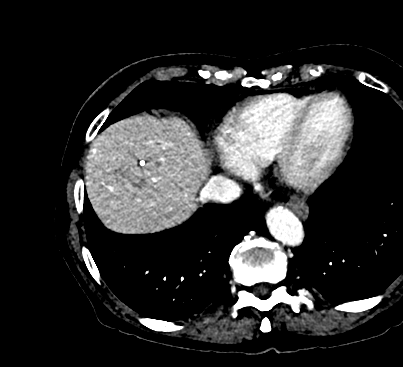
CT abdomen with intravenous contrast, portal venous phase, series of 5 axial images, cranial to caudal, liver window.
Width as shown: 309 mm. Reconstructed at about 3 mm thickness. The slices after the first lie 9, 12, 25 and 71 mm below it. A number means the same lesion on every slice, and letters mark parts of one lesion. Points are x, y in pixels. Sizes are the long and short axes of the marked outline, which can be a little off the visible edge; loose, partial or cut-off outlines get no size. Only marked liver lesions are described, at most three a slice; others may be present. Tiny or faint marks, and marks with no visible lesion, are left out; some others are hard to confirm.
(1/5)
(1) Slightly hypoattenuating focal lesion in the right liver lobe. It is hypoattenuating to the liver parenchyma by about 15 HU (105 versus 120 HU). Location on the image: (138, 180).
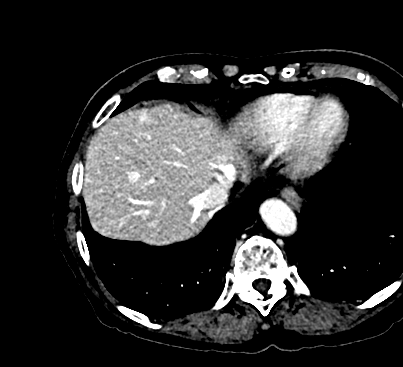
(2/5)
(2) There is a hyperattenuating lesion in the right lobe, measuring about 0.8 cm. At this size it is too small to characterize. Position: (133, 175).
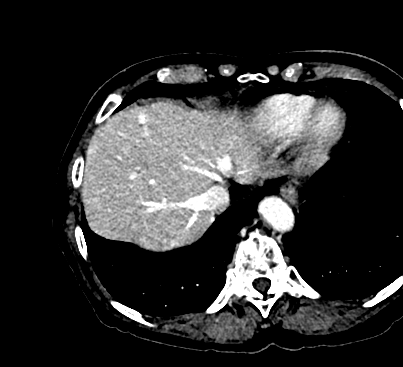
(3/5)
(3) There is a hyperattenuating lesion in the right hepatic lobe, toward the front, measuring about 0.6 cm. At this size it is too small to characterize. Position: (142, 117).
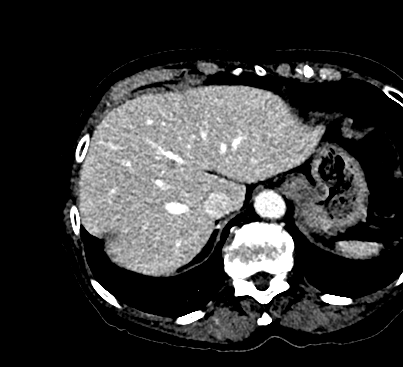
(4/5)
No marked lesion here. Liver attenuation is about 125 HU.
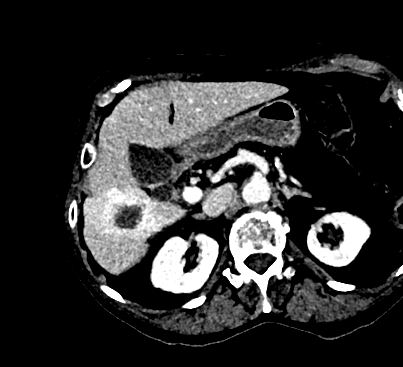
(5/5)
(4) Hypoattenuating lesion in the right hepatic lobe, about 2.4 x 2.1 cm. It enhances only in part, measuring from about 30 to 100 HU.
Impression: Four liver lesions are marked in the scan in the right lobe. The largest spans 27 mm transverse, 21 mm anteroposterior and 21 mm craniocaudal, volume about 6 mL.